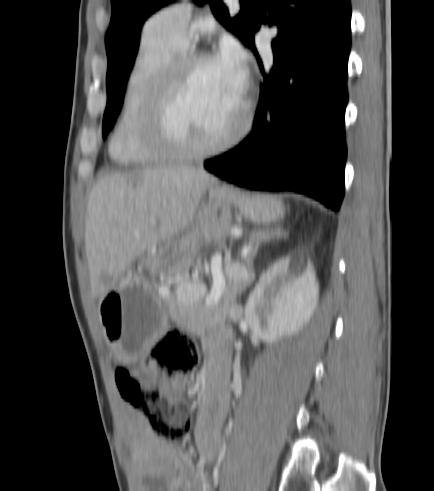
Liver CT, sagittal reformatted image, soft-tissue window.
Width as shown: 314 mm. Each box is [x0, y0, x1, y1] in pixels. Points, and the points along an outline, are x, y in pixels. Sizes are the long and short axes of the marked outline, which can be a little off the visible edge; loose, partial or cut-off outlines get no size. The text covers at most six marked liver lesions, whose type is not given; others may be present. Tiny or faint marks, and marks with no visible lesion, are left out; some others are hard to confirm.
Description: This plane shows two marked liver lesions. (1) Hypoattenuating focal lesion in the left lobe, at (134, 178). (2) Hypoattenuating focal lesion, 12 by 10 mm, in the left liver lobe, within [99, 270, 112, 286]. Lesion 1 is hypoattenuating to the liver parenchyma by about 30 HU (65 versus 95 HU).
Summary: Multiple liver lesions in the left lobe.